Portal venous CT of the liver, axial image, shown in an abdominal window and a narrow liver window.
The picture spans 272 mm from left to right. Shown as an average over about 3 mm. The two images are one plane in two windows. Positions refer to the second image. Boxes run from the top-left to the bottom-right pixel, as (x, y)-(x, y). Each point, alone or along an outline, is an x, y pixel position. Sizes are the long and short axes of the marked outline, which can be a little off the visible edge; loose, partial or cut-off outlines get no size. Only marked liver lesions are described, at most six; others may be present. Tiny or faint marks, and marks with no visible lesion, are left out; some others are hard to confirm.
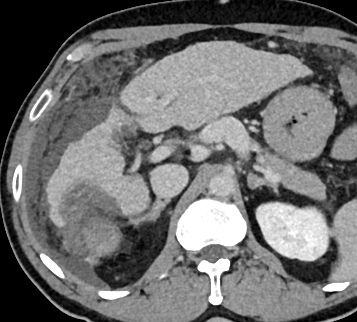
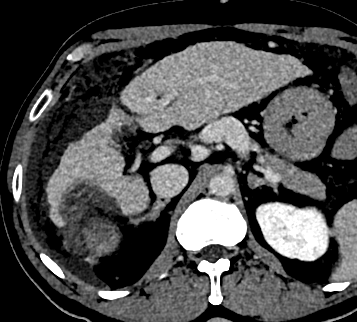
Description: This slice shows a rounded hypoattenuating lesion in the right hepatic lobe, posteriorly, subcapsular, about 5.7 x 4.8 cm. It measures about 45 HU against about 105 HU in the liver around it. It enhances only in part, measuring from about 10 to 75 HU. Its bounding box is (61, 185)-(120, 255).
Conclusion: Rounded hypoattenuating lesion in the right hepatic lobe, up to 5.7 cm here.